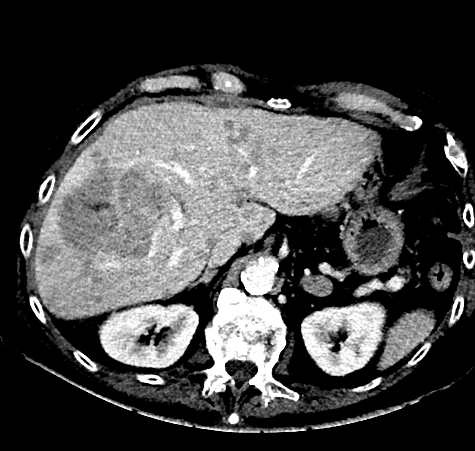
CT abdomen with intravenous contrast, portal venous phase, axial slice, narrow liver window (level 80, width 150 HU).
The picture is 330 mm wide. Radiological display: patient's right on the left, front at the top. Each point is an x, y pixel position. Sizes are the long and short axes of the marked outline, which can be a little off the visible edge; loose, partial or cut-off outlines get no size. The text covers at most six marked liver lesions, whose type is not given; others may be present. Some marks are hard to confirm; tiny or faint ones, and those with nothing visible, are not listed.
Description: This slice shows at least three marked areas, which belong to at least two liver lesions. (1a) Lobulated hypoattenuating part mainly in the right lobe, 80 x 79 mm overall, at (114, 211). (1b) 14 x 10 mm ovoid hypoattenuating part in the right lobe, at (47, 254). (2) 7 mm hypoattenuating focal lesion in the left liver lobe, at (228, 124). At this size, lesion 2 is too small to characterize. Part 1a measures about 85 HU against about 110 HU in the liver around it. Its outline is notched, as when neighboring lesions touch.
Summary: Multiple liver lesions in both lobes, up to 8.0 cm here. All are hypoattenuating to the liver.